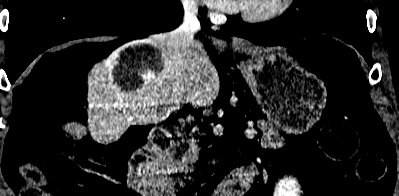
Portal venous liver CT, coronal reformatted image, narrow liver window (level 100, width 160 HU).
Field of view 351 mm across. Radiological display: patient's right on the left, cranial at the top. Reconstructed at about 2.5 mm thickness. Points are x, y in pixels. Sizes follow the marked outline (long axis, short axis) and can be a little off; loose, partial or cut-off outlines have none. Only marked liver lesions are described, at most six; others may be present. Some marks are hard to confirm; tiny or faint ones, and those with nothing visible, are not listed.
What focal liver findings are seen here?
This plane shows a hypoattenuating mass lesion in the liver.
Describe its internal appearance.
It measures about 40 HU against about 125 HU in the liver around it. It is well circumscribed.
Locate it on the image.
Position: (133, 61).